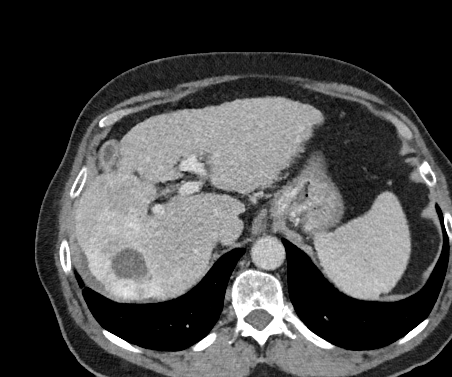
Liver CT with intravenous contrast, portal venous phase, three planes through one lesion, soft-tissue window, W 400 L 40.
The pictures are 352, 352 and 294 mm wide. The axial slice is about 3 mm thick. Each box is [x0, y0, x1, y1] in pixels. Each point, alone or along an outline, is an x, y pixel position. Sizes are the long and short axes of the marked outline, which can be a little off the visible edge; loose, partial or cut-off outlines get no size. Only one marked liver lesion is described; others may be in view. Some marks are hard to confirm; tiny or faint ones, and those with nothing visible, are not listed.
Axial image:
Round faintly hypoattenuating lesion in the right hepatic lobe, about 27 x 24 mm. It is hypoattenuating to the liver parenchyma by about 15 HU (95 versus 110 HU). Location on the image: [106, 181, 135, 213].
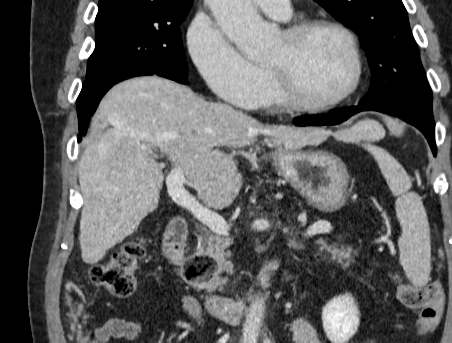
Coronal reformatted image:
30 x 23 mm. Its bounding box is [106, 136, 138, 171].
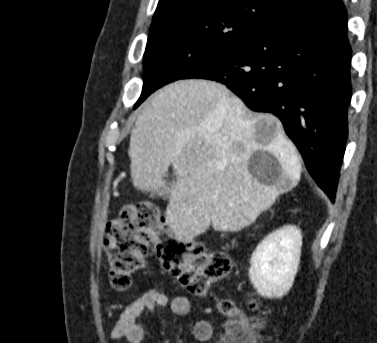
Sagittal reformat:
30 x 24 mm. Its bounding box is [181, 136, 214, 170].
Summary: The lesion has a longest axial diameter of 27 mm over all slices, spans 29 mm from top to bottom and holds about 9.8 mL.